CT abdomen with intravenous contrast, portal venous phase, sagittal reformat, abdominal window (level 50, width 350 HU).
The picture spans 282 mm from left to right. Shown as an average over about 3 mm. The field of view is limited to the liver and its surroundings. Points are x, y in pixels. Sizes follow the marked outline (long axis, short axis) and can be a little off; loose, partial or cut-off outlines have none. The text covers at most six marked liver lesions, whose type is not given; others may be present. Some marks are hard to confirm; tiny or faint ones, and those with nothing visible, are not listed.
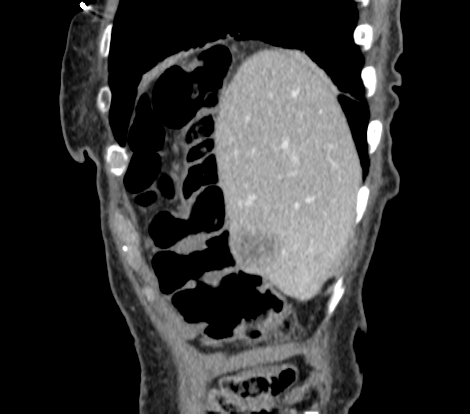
On this image: Hypoattenuating lesion in the right lobe, subcapsular, about 2.9 x 2.4 cm. It is hypoattenuating to the liver parenchyma by about 40 HU (70 versus 110 HU).
IMPRESSION: Hypoattenuating lesion in the right lobe, 2.9 cm on this plane.